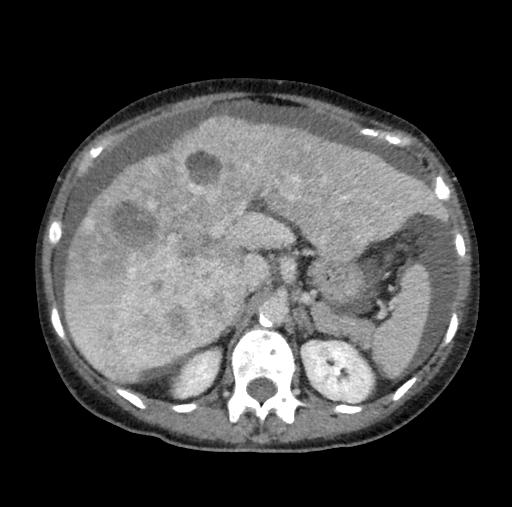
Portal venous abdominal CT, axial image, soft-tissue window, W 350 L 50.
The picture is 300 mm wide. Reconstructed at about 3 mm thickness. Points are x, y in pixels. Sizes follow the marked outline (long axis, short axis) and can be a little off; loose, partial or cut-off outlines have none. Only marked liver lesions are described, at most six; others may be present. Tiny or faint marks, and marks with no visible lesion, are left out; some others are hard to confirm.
At least six marked liver lesions are seen on this slice. (1) Hypoattenuating, poorly enhancing mass mostly in the right hepatic lobe, at (131, 225). (2) Round hypoattenuating focal lesion, 21 by 20 mm, in the liver, at (203, 168). (3) Ovoid hypoattenuating lesion, in the right hepatic lobe, at (177, 319). This slice passes near its lower end. (4) Hypoattenuating focal lesion in the right liver lobe, at (110, 265). This slice passes near its lower end. (5) Hypoattenuating lesion, 8 by 6 mm, in the right lobe, at (155, 286). (6) Hypoattenuating focal lesion in the liver, at (214, 305). At this size, lesion 5 is too small to characterize. Lesion 1's attenuation is about 45 HU; the adjacent liver is about 95 HU.